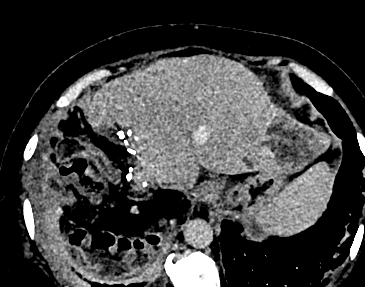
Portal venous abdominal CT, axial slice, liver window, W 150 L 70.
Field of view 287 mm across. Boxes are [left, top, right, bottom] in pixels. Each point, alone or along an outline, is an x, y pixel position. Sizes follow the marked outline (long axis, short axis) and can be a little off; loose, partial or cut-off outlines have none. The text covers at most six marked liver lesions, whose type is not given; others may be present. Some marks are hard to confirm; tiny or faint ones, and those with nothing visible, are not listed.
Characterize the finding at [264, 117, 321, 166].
Ovoid hypoattenuating, poorly enhancing mass in the liver, about 4.5 x 3.4 cm. Its attenuation is about 45 HU; the adjacent liver is about 80 HU.
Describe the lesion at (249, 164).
Hypoattenuating lesion in the liver.